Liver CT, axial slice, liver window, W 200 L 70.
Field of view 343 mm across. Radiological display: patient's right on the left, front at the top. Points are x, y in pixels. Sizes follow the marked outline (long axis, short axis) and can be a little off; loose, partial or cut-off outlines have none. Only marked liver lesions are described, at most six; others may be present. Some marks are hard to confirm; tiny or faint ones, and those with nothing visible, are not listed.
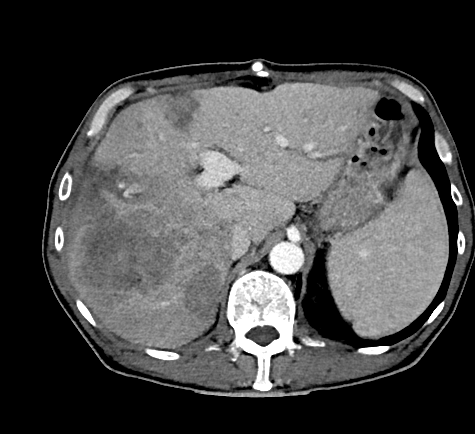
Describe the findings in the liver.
There are at least four marked areas on this slice; they are parts of at least two liver lesions. (1a) Large lobulated hypoattenuating part in the right hepatic lobe, at (139, 251). (1b) Mildly hypoattenuating part, 40 x 31 mm, mostly in the right hepatic lobe, at (203, 290). (2) 34 x 29 mm rounded hypoattenuating mass in the liver, at (179, 107). (1c) Mildly hypoattenuating part, in the liver, at (217, 234).
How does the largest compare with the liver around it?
Part 1a is hypoattenuating to the liver parenchyma by about 20 HU (55 versus 75 HU). It may consist of adjoining lesions.